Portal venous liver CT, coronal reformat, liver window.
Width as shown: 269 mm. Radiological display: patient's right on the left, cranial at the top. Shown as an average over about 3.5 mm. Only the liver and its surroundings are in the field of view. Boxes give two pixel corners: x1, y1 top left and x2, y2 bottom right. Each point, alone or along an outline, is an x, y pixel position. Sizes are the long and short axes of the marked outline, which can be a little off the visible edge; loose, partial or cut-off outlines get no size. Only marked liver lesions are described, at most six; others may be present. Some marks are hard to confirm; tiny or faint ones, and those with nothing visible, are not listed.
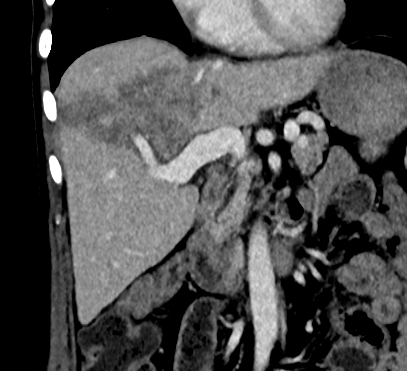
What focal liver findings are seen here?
There is a hypoattenuating mass lesion mainly in the right lobe, measuring about 9.2 x 5.6 cm.
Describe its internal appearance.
Its attenuation is about 75 HU; the adjacent liver is about 100 HU.
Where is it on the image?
It lies within x1=64 y1=67 x2=200 y2=150.